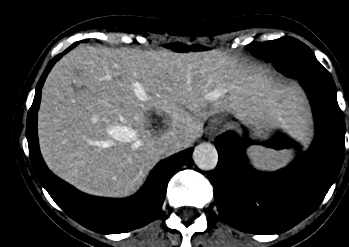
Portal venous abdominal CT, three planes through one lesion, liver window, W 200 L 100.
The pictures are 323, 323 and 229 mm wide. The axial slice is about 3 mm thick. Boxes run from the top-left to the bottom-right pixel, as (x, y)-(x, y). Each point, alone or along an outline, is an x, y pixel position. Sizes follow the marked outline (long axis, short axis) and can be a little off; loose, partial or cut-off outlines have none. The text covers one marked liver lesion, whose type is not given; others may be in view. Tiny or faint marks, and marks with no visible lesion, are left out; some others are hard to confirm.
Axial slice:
This slice shows a round hypoattenuating lesion in the liver, about 28 x 26 mm. It is hypoattenuating to the liver parenchyma by about 40 HU (70 versus 110 HU). Its bounding box is (144, 108)-(171, 137).
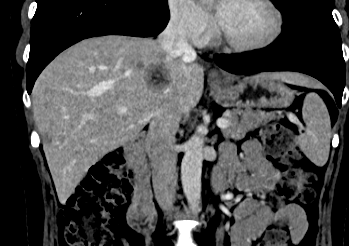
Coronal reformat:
30 x 25 mm. Its bounding box is (144, 60)-(171, 92).
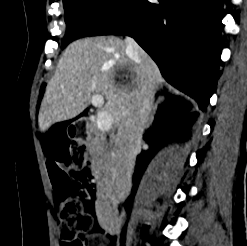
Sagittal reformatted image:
31 x 27 mm. Its bounding box is (109, 60)-(137, 92).
Summary: The lesion is 2.6 x 2.8 x 3.1 cm in extent (transverse x anteroposterior x craniocaudal), about 11 mL.